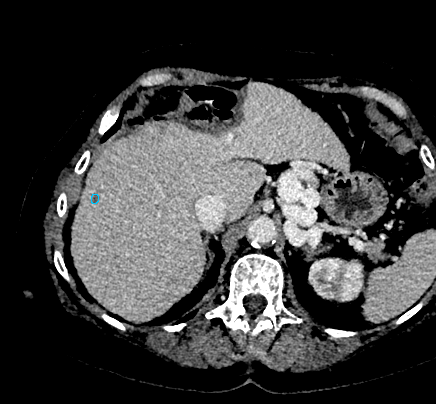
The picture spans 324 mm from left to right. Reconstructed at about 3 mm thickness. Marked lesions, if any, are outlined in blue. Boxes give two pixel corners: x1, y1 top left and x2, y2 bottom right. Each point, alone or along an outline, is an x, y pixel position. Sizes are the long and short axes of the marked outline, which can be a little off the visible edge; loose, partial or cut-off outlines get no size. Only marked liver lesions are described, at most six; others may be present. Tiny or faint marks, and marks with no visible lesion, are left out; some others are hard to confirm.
Liver CT, portal venous phase, axial slice, liver window, W 200 L 80.
On this image: This slice shows a hypoattenuating lesion in the right liver lobe, about 6 mm. At this size it is too small to characterize.
Impression: Hypoattenuating lesion, 6 mm, in the right liver lobe.